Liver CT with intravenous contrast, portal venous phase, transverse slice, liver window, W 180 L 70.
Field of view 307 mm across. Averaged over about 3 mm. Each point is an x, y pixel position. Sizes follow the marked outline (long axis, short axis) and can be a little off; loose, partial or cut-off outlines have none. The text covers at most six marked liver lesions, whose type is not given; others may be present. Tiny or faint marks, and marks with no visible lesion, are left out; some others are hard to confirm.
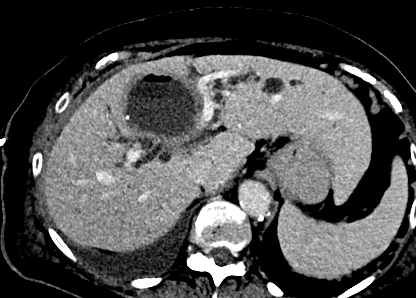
{"findings": "This slice shows three marked liver lesions. (1) 56 x 47 mm round hypoattenuating lesion in the liver, at (161, 104). (2) Hypoattenuating lesion, 16 x 12 mm, in the left liver lobe, at (273, 85). (3) 10 x 10 mm hypoattenuating lesion in the liver, at (164, 155).", "appearance": "Lesion 1 is hypoattenuating to the liver parenchyma by about 65 HU (15 versus 80 HU).", "impression": "Three liver lesions, the largest 5.6 cm on this slice. All are hypoattenuating to the liver."}